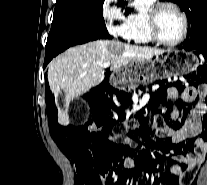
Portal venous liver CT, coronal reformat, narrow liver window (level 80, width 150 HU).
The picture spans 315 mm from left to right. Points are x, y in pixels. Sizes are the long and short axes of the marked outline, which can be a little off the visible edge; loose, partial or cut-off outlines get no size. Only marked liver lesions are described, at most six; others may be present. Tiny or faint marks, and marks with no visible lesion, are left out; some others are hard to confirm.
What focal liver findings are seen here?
This plane shows two marked liver lesions. (1) 28 x 23 mm hypoattenuating lesion mostly in the left hepatic lobe, at (117, 48). (2) Hypoattenuating, poorly enhancing lesion, 30 x 17 mm, in the right hepatic lobe, at (62, 102).
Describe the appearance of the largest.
Lesion 1 measures about 90 HU against about 120 HU in the liver around it.